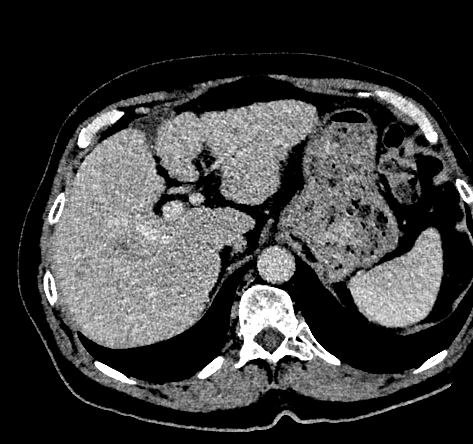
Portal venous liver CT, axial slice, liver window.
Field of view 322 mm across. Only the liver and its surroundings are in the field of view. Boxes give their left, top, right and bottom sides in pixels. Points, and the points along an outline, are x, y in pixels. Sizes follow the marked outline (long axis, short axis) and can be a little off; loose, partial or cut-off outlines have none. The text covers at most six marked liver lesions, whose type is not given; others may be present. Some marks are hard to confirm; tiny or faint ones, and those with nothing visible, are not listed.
FINDINGS: This slice shows a hypoattenuating focal lesion in the right lobe. It measures about 65 HU against about 85 HU in the liver around it. Location on the image: (125, 246).
Summary: Hypoattenuating focal lesion in the right lobe.